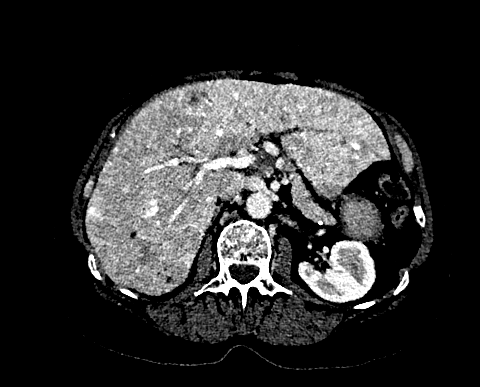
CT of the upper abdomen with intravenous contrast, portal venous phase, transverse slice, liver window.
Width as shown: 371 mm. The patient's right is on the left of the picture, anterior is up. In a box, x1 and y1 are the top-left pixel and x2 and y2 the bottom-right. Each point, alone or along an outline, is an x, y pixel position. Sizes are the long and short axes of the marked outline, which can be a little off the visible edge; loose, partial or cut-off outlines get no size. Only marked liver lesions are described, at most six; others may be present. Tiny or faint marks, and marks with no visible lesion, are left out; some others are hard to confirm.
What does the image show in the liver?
This slice shows at least seven marked areas, which belong to at least six liver lesions. (1a) Lobulated faintly hypoattenuating part in the right hepatic lobe, toward the back, at (173, 270). (1b) Slightly hypoattenuating part mostly in the right hepatic lobe, at (188, 242). (2) Hypoattenuating focal lesion, in the left hepatic lobe, at (308, 153). (3) Hypoattenuating lesion, in the left liver lobe, at (203, 94). (4) 0.5 cm hypoattenuating lesion in the right lobe, within x1=130 y1=232 x2=135 y2=237. (5) Hypoattenuating lesion in the left lobe, at (343, 141). This slice passes near its lower end. Lesion 4 is too small to characterize.
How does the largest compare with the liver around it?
Part 1a's attenuation is about 105 HU; the adjacent liver is about 120 HU. Its outline is notched, as when neighboring lesions touch.